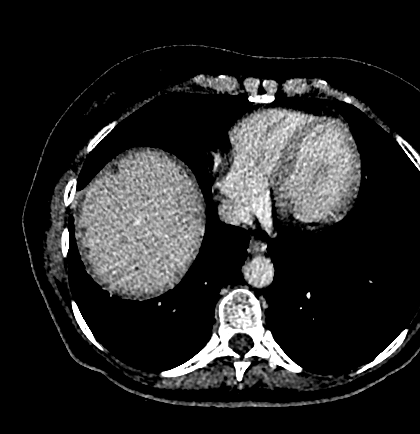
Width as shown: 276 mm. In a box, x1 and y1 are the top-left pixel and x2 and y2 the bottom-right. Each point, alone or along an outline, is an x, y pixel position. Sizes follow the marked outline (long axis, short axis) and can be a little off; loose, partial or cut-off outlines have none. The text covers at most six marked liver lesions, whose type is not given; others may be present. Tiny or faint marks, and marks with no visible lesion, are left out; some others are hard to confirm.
Portal venous abdominal CT, axial image, liver window, W 180 L 90.
{"findings": "There is a hypoattenuating lesion in the right liver lobe, measuring about 0.6 cm. It is too small to characterize.", "position": "It lies within x1=111 y1=165 x2=118 y2=173.", "impression": "Hypoattenuating lesion, 6 mm, in the right liver lobe."}